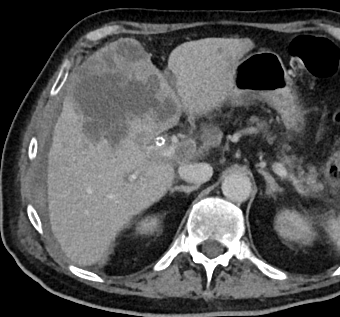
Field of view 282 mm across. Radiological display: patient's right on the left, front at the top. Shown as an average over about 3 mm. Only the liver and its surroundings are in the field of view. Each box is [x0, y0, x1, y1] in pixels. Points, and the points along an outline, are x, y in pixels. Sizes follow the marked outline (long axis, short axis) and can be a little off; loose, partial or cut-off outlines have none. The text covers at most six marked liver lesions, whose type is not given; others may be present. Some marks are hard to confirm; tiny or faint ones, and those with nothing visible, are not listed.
CT of the liver with intravenous contrast, portal venous phase, axial image, soft-tissue window, W 360 L 60.
Description: This slice shows at least two marked liver lesions. (1) Lobulated hypoattenuating, poorly enhancing mass, 9.7 x 9.2 cm overall, in the liver, within [66, 40, 177, 148]. (2) Hypoattenuating focal lesion, 0.3 cm, in the left liver lobe, within [218, 48, 221, 51]. At this size, lesion 2 is too small to characterize. Lesion 1 is hypoattenuating to the liver parenchyma by about 55 HU (35 versus 90 HU). It may consist of adjoining lesions.
Conclusion: Multiple liver lesions, up to 9.7 cm here.